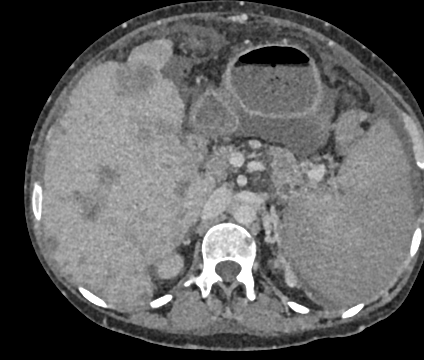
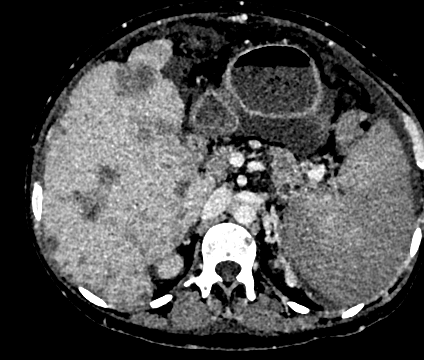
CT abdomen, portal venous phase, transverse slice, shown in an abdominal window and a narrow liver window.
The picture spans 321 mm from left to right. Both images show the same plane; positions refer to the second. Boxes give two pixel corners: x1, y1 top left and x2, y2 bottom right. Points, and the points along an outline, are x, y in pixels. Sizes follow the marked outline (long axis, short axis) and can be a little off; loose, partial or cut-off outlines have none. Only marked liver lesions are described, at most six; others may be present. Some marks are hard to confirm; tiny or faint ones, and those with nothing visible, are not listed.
FINDINGS: This slice shows at least seven marked areas, which belong to at least five liver lesions. (1a) Rounded hypoattenuating, poorly enhancing part, in the liver, at (134, 79). It is larger on the slices above. (1b) Hypoattenuating part in the right liver lobe, at (92, 203). This slice passes near its lower end. (2) Hypoattenuating focal lesion in the liver, at (149, 130). (1c) Hypoattenuating, poorly enhancing part, in the right lobe, at (107, 176). This slice passes near its lower end. (3) 14 x 12 mm rounded hypoattenuating focal lesion in the right hepatic lobe, posteriorly, within x1=42 y1=236 x2=58 y2=252. (4) Oval poorly enhancing, hypoattenuating lesion, 15 x 10 mm, in the liver, within x1=175 y1=180 x2=189 y2=197. Part 1a's attenuation is about 60 HU; the adjacent liver is about 100 HU.
Impression: Multiple liver lesions. All are hypoattenuating to the liver.